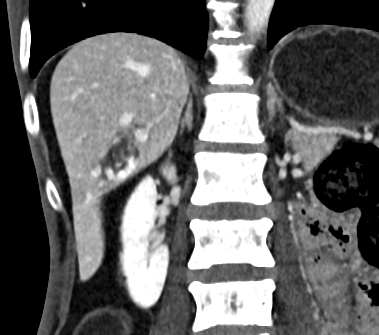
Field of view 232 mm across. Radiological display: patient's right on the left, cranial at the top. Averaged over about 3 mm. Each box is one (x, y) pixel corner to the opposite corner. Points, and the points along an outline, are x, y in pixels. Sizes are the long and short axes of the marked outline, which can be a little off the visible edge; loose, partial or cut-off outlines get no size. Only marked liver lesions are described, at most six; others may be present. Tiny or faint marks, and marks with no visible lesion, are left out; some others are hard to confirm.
Portal venous liver CT, coronal reformatted image, liver window, W 200 L 100.
Findings: A heterogeneously enhancing mass lesion is seen in the right liver lobe. Its values run from about 50 to 190 HU. Location on the image: (118, 161).
Impression: Heterogeneously enhancing mass lesion in the right liver lobe.